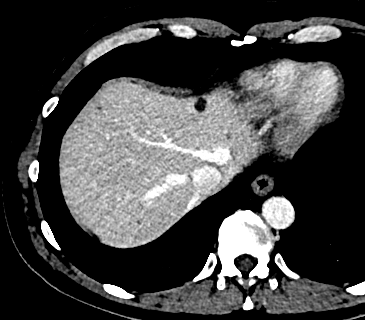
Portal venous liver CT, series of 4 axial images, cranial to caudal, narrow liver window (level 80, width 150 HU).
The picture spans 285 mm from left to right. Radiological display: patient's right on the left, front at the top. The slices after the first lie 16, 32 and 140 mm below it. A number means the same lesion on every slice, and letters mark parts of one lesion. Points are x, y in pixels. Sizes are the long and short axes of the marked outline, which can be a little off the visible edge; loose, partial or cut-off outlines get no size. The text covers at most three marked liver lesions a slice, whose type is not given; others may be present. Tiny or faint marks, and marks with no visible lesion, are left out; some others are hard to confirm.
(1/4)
This slice shows three marked liver lesions. (1) 1.0 x 0.9 cm round hypoattenuating lesion in the liver, at (200, 105). (2) 0.4 cm hypoattenuating lesion in the liver, at (228, 136). (3) Hypoattenuating lesion, 0.3 cm, in the right lobe, anteriorly, at (99, 107). At this size, lesions 2 and 3 are too small to characterize. Lesion 1 measures about 10 HU against about 105 HU in the liver around it. It is well defined.
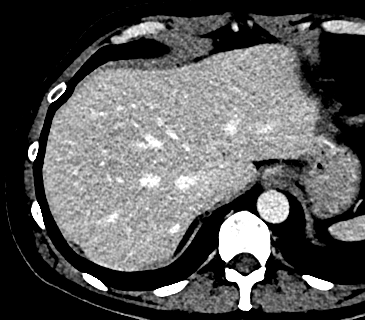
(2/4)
No marked lesion here. The liver measures about 105 HU.
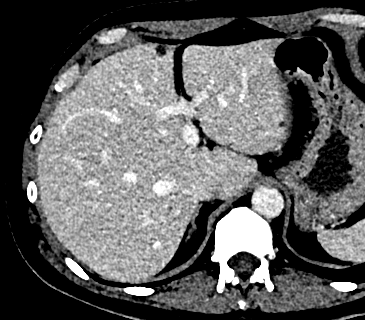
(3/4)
Two marked liver lesions are seen on this slice. (4) 0.9 cm hypoattenuating focal lesion in the liver, subcapsular, at (161, 50). (5) Hypoattenuating lesion, 0.5 cm, in the left hepatic lobe, at (282, 124). At this size, both are too small to characterize.
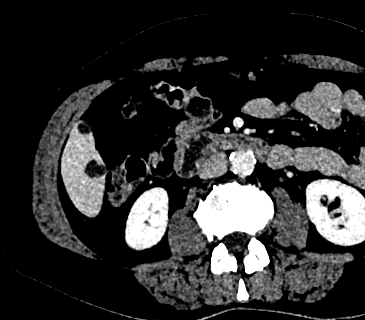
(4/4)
This slice shows two marked liver lesions. (6) 1.5 x 1.3 cm round hypoattenuating focal lesion in the right hepatic lobe, at (93, 169). (7) 1.1 x 1.0 cm rounded hypoattenuating focal lesion in the right lobe, at (84, 128). Lesion 6 is hypoattenuating to the liver parenchyma by about 95 HU (15 versus 110 HU). It is well defined.
Impression: These slices show seven marked liver lesions in both lobes. The largest is 1.5 x 1.3 x 1.3 cm in extent (transverse x anteroposterior x craniocaudal), about 1.2 mL.